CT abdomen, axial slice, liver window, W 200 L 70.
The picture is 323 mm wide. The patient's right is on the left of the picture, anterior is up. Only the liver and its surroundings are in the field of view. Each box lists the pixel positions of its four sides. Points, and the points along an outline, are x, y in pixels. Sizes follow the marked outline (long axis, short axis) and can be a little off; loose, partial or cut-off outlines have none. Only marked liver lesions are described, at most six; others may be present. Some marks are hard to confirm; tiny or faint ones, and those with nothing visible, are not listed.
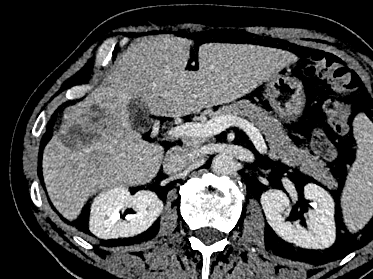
There is a hypoattenuating lesion in the right hepatic lobe. It is hypoattenuating to the liver parenchyma by about 25 HU (55 versus 80 HU). Position: (96, 125).